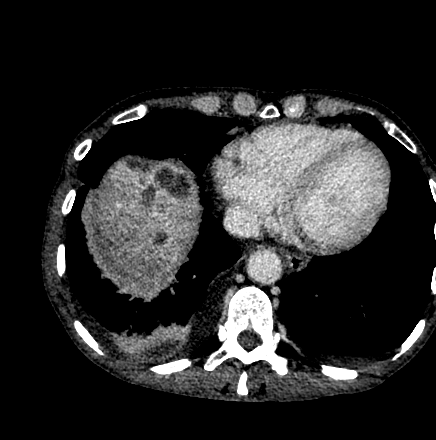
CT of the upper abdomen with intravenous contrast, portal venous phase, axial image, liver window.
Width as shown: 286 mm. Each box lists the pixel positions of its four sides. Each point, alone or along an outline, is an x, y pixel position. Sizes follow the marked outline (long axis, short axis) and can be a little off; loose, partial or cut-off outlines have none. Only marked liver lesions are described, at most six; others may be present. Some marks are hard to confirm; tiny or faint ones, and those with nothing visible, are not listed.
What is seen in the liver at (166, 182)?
Hypoattenuating mass in the liver. This slice passes near its upper end. It is hypoattenuating to the liver parenchyma by about 55 HU (55 versus 110 HU). It enhances only in part, measuring from about 30 to 115 HU. It could be a cluster of lesions or two adjacent lesions that have merged. It is well circumscribed.
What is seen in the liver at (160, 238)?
Rounded poorly enhancing, hypoattenuating lesion in the right lobe. It is larger on the slices below. It is hypoattenuating to the liver parenchyma by about 60 HU (45 versus 105 HU). It is well defined.